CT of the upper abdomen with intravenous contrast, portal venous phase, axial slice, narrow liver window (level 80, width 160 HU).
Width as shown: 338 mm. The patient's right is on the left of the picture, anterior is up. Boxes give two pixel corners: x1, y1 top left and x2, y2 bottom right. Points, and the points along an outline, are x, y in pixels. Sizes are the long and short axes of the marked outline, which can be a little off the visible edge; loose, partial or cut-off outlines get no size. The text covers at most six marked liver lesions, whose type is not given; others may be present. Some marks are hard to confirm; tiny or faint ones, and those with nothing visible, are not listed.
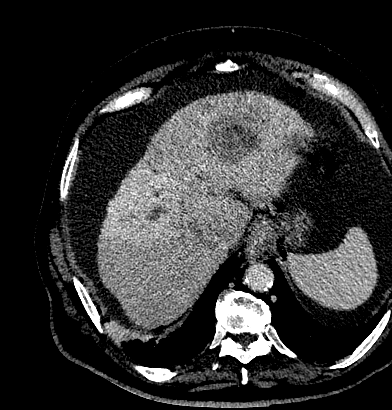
{"findings": "This slice shows at least two marked liver lesions. (1) Hypoattenuating lesion, in the left lobe, at (231, 137). (2) 1.2 x 0.8 cm ovoid hypoattenuating, poorly enhancing focal lesion in the right hepatic lobe, within x1=147 y1=210 x2=159 y2=220.", "appearance": "Lesion 1 measures about 65 HU against about 90 HU in the liver around it.", "impression": "Multiple liver lesions in both lobes."}